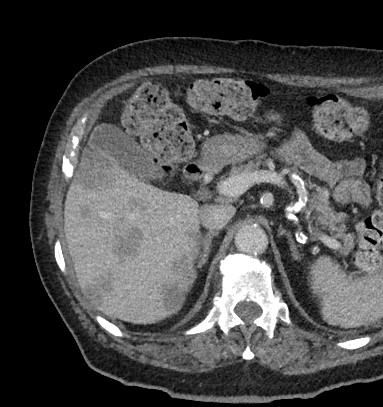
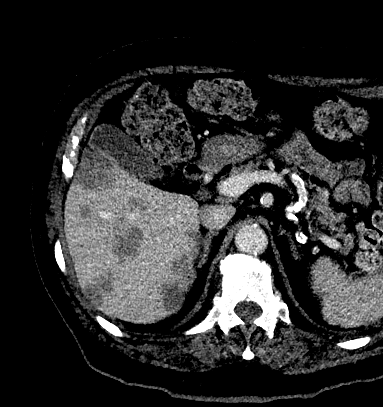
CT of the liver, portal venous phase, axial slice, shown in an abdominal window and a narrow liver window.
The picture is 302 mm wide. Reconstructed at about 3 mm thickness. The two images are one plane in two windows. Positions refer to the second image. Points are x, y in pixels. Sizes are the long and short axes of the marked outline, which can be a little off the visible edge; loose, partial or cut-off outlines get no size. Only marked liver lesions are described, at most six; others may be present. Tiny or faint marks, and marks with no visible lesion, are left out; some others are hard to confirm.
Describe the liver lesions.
There are seven marked areas on this slice; they are parts of four liver lesions. (1) Round hypoattenuating, poorly enhancing mass, 36 x 34 mm, in the right hepatic lobe, at (96, 171). (2a) 49 x 20 mm hypoattenuating, poorly enhancing part in the right lobe, toward the back, subcapsular, at (173, 293). (2b) 30 x 25 mm hypoattenuating part in the right lobe, at (127, 242). (3) 27 x 17 mm oval hypoattenuating lesion in the right lobe, posteriorly, at (95, 290). (2c) 15 x 9 mm hypoattenuating part in the right liver lobe, at (135, 203). (4) Hypoattenuating lesion, 8 mm, in the right liver lobe, at (85, 211). At this size, lesion 4 is too small to characterize.
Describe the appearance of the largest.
Lesion 1's attenuation is about 55 HU; the adjacent liver is about 95 HU.